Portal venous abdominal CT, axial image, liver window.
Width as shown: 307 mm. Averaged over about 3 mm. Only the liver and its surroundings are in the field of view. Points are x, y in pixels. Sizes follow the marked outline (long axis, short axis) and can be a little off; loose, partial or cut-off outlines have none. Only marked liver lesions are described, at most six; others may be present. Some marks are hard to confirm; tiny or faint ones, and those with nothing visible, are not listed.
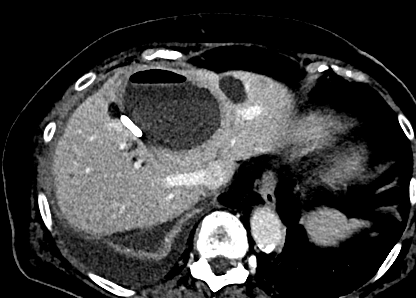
- Findings: This slice shows two marked liver lesions. (1) Hypoattenuating lesion, 8.3 x 5.8 cm, in the liver, at (174, 113). (2) Ovoid hypoattenuating focal lesion, 2.3 x 1.6 cm, in the left hepatic lobe, at (233, 88).
- Appearance: Lesion 1 is hypoattenuating to the liver parenchyma by about 65 HU (20 versus 85 HU). Its attenuation is heterogeneous. Its margin is well defined. It contains markedly hyperattenuating material (over 1000 HU).
- Impression: Multiple liver lesions, up to 8.3 cm here.